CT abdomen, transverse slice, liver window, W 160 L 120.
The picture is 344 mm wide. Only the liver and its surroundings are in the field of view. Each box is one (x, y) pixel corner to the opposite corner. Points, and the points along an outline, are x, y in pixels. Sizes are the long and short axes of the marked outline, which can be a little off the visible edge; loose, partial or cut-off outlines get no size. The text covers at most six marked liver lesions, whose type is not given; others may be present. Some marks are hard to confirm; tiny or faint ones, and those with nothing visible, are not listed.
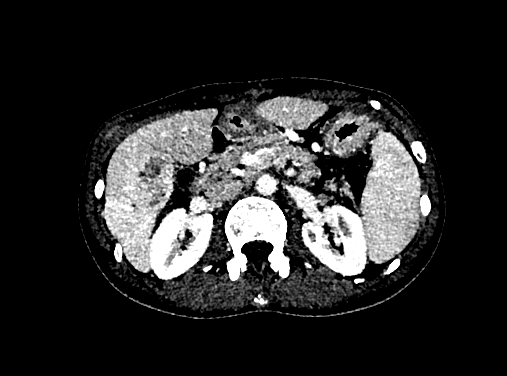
FINDINGS: There is a hypoattenuating mass lesion in the right hepatic lobe. It is hypoattenuating to the liver parenchyma by about 35 HU (120 versus 155 HU). It may consist of adjoining lesions. It lies at (156, 192).
Impression: Hypoattenuating mass lesion in the right hepatic lobe.